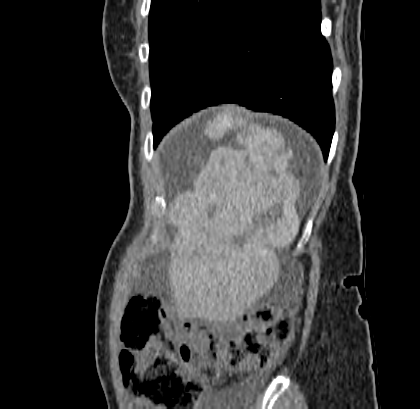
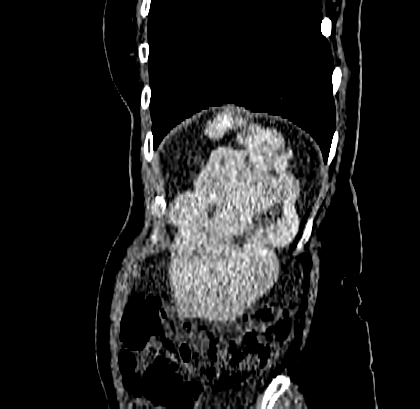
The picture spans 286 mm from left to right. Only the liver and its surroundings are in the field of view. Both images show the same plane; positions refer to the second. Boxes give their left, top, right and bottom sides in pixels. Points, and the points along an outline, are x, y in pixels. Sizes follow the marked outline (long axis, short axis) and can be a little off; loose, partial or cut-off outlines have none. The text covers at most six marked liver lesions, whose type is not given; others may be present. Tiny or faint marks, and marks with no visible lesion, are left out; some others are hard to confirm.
Liver CT with intravenous contrast, portal venous phase, sagittal reconstruction, shown in an abdominal window and a narrow liver window.
Description: At least four marked liver lesions are seen on this plane. (1) Poorly enhancing, hypoattenuating lesion, 23 by 12 mm, in the right liver lobe, within left=255, top=203, right=283, bottom=225. (2) 14 by 12 mm hypoattenuating lesion in the right liver lobe, within left=232, top=235, right=250, bottom=249. (3) Hypoattenuating, poorly enhancing focal lesion, in the right hepatic lobe, at (212, 212). This plane passes near its edge. (4) Hypoattenuating lesion, in the right lobe, at (275, 174). Only its margin lies in this plane. Lesion 1 is hypoattenuating to the liver parenchyma by about 50 HU (45 versus 95 HU).
Conclusion: Multiple liver lesions in the right lobe. All are hypoattenuating to the liver.